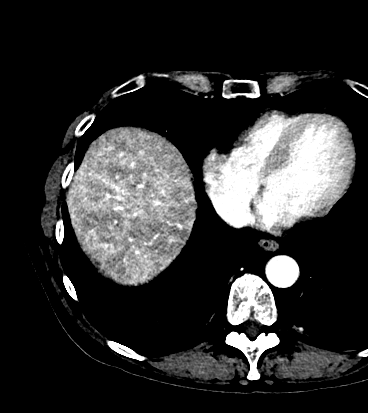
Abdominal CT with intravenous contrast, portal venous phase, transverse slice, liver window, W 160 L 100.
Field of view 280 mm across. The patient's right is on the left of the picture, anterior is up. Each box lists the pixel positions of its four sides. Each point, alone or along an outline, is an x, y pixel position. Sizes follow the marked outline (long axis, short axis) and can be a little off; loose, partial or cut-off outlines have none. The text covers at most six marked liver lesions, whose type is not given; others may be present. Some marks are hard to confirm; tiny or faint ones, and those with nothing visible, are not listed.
A hypoattenuating lesion is seen in the right liver lobe. Its attenuation is about 105 HU; the adjacent liver is about 125 HU. Position: (91, 219).